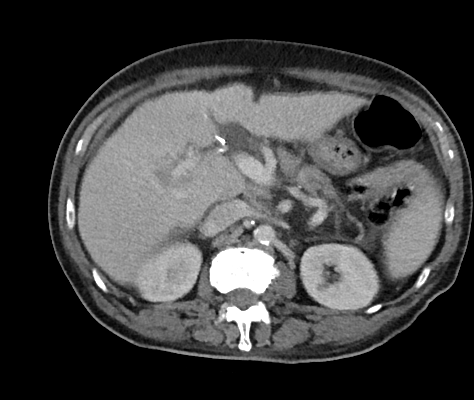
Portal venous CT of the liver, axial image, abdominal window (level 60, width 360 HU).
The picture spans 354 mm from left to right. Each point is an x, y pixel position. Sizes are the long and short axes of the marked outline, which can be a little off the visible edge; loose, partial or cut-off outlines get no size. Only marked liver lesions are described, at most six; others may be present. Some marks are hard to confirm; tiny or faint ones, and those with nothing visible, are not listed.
- Findings: This slice shows a hypoattenuating lesion in the liver. It is larger on the slices below.
- Appearance: It is hypoattenuating to the liver parenchyma by about 30 HU (75 versus 105 HU).
- Position: (164, 174).
- Impression: Hypoattenuating lesion in the liver on this slice.